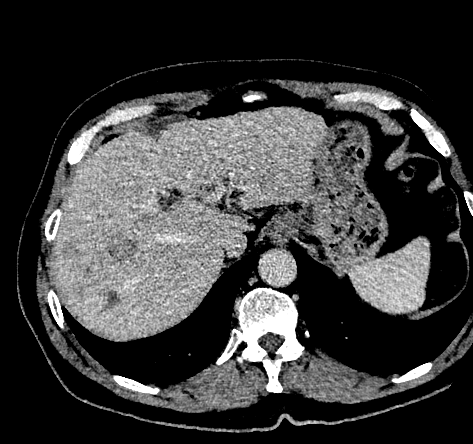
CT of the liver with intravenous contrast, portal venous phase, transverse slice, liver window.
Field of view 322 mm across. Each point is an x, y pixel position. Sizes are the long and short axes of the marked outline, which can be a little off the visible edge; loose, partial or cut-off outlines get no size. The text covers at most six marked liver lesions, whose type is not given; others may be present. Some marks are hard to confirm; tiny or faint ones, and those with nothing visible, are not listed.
- Findings: This slice shows three marked liver lesions. (1) Hypoattenuating lesion, 21 by 20 mm, in the right hepatic lobe, at (122, 247). (2) Hypoattenuating focal lesion, in the right liver lobe, posteriorly, at (112, 298). It is larger on the slices above. (3) Slightly hypoattenuating lesion in the right liver lobe, at (69, 250).
- Appearance: Lesion 1 measures about 60 HU against about 80 HU in the liver around it.
- Impression: Three liver lesions in the right lobe on this slice. All are hypoattenuating to the liver.